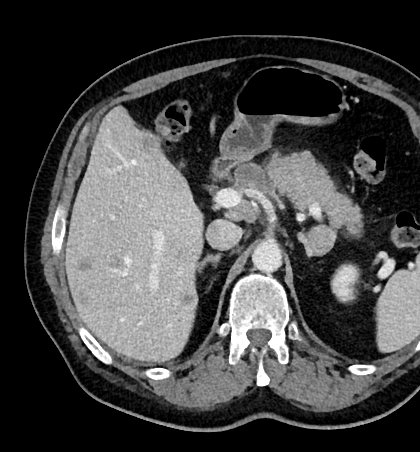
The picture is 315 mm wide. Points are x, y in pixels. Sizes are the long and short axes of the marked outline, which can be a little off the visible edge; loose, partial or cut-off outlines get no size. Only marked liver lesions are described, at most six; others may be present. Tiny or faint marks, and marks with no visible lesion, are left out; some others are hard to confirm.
Abdominal CT with intravenous contrast, portal venous phase, axial slice, soft-tissue window, W 350 L 50.
At least four marked liver lesions are seen on this slice. (1) Round hypoattenuating lesion in the liver, at (148, 143). This slice passes near its lower end. (2) Round hypoattenuating lesion, 11 by 9 mm, in the right hepatic lobe, at (83, 265). (3) 10 by 8 mm hypoattenuating focal lesion in the right hepatic lobe, toward the back, at (186, 299). (4) 9 by 7 mm hypoattenuating focal lesion in the right hepatic lobe, at (117, 263). Lesion 1 is hypoattenuating to the liver parenchyma by about 35 HU (70 versus 105 HU).